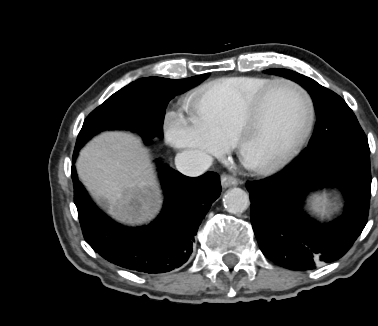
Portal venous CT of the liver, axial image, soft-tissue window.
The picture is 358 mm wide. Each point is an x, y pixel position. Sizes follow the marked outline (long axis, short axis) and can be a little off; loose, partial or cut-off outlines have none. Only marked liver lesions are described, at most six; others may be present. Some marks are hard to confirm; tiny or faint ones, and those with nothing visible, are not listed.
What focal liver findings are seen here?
There is an oval hypoattenuating mass in the right hepatic lobe. It is larger on the slices below.
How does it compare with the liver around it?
It is hypoattenuating to the liver parenchyma by about 45 HU (60 versus 105 HU).
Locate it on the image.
Location on the image: (135, 203).